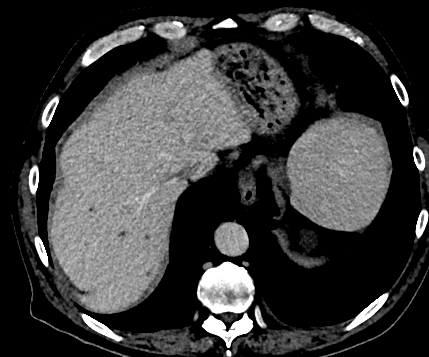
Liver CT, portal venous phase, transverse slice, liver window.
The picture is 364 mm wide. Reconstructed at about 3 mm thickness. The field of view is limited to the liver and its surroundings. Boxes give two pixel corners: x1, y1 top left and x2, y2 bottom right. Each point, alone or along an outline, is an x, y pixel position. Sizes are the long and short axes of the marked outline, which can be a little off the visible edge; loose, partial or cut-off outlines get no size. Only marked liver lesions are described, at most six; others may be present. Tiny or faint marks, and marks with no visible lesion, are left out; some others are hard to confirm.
Description: At least three marked liver lesions are seen on this slice. (1) Hypoattenuating focal lesion, 6 mm, in the right hepatic lobe, outline 122,231 124,231 125,234 123,236 120,236 119,233. (2) Hypoattenuating focal lesion, 4 mm, in the right liver lobe, outline 145,235 148,235 148,238 145,238. (3) 4 mm hypoattenuating lesion in the right liver lobe, within x1=89 y1=207 x2=93 y2=210. All are too small to characterize.
Impression: Multiple liver lesions in the right lobe, up to 6 mm here. All are hypoattenuating to the liver.